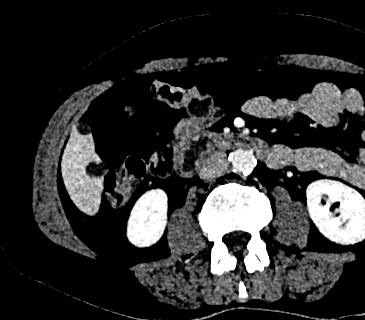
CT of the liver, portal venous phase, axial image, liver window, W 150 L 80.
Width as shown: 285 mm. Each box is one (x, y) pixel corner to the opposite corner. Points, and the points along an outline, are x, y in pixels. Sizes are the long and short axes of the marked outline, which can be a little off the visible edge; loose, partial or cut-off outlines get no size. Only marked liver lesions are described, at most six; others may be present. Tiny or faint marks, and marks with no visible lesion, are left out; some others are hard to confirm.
This slice shows two marked liver lesions. (1) 14 x 12 mm hypoattenuating lesion in the right liver lobe, abutting the liver capsule, outline 90,162 96,162 102,166 103,171 100,175 91,176 86,172 86,167. (2) Rounded hypoattenuating lesion, 11 x 10 mm, in the right lobe, outline 80,122 88,123 90,127 88,133 82,134 77,130 77,126. Lesion 1's attenuation is about 10 HU; the adjacent liver is about 110 HU. It is well circumscribed.